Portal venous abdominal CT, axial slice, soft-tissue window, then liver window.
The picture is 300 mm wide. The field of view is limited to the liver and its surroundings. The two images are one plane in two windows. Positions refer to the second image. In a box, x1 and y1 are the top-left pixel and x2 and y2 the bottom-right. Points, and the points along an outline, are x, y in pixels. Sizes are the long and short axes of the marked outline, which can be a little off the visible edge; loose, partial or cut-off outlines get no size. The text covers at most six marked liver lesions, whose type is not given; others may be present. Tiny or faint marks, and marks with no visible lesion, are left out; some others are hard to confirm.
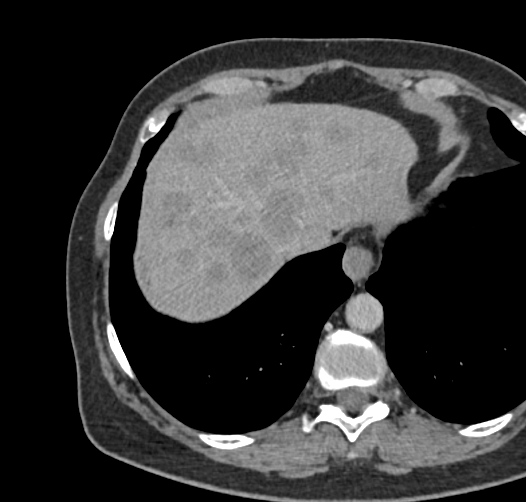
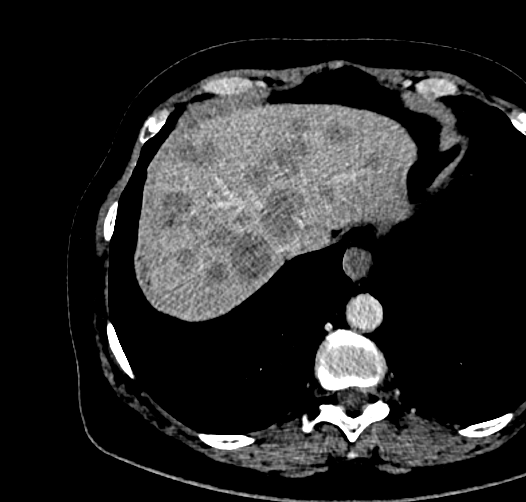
Findings: There are eight marked areas on this slice; they are parts of five liver lesions. (1a) Hypoattenuating part in the liver, 7.2 x 3.7 cm overall, outline 275,188 287,188 303,197 305,206 298,219 297,231 285,240 272,242 271,264 263,274 249,279 231,273 221,282 208,280 205,274 208,266 226,258 209,243 208,233 217,228 259,233 259,213 267,195. (1b) Mildly hypoattenuating part, in the liver, at (283, 161). (2a) Faintly hypoattenuating part in the right lobe, at (173, 210). This slice passes near its upper end. (2b) Ovoid hypoattenuating part, mainly in the right lobe, at (198, 153). This slice passes near its upper end. (3) Rounded hypoattenuating lesion, 1.4 x 1.2 cm, in the left hepatic lobe, outline 333,122 337,122 347,128 348,137 346,140 342,142 332,142 327,137 326,130. (4) Hypoattenuating lesion in the left hepatic lobe, at (328, 192). This slice passes near its upper end. Part 1a measures about 60 HU against about 80 HU in the liver around it. It could be a cluster of lesions or two adjacent lesions that have merged.
Summary: Multiple liver lesions in both lobes. All are hypoattenuating to the liver.